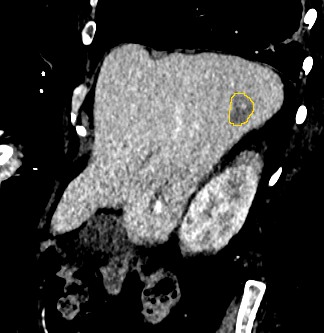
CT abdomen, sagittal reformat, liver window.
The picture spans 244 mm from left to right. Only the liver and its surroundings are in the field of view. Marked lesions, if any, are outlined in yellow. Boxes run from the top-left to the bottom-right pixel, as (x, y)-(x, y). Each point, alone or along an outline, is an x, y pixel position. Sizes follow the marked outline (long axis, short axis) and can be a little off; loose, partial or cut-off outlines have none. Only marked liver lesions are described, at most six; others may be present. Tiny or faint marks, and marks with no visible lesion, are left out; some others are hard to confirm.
There is an ovoid hypoattenuating lesion in the right liver lobe, toward the back, measuring about 24 x 17 mm. It is hypoattenuating to the liver parenchyma by about 30 HU (60 versus 90 HU).